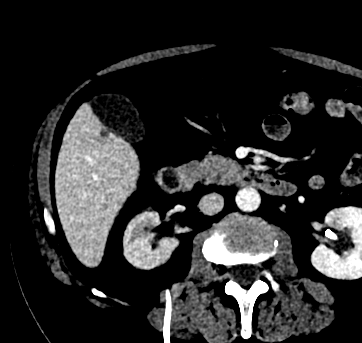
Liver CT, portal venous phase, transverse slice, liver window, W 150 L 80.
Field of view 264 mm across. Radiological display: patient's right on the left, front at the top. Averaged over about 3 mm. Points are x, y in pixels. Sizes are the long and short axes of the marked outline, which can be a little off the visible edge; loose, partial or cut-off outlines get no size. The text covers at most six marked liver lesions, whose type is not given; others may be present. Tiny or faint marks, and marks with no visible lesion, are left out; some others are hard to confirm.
Findings: Hypoattenuating lesion in the right hepatic lobe, about 0.8 cm. It is too small to characterize. Position: (104, 134).
Conclusion: Hypoattenuating lesion in the right hepatic lobe, 8 mm on this slice.